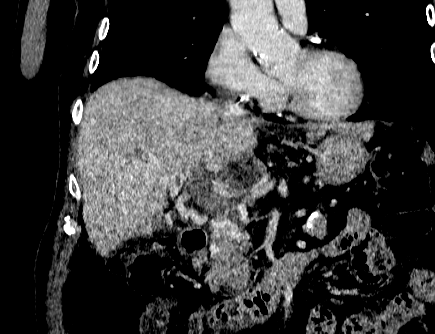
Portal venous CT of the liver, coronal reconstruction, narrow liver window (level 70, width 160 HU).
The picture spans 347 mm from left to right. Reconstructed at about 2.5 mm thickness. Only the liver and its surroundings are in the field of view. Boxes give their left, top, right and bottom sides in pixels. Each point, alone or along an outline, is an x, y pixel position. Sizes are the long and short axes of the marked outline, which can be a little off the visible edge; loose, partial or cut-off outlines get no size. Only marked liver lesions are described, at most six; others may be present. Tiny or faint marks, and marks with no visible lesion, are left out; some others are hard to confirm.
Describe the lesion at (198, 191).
Poorly enhancing, hypoattenuating lesion in the liver. It measures about 45 HU against about 75 HU in the liver around it.
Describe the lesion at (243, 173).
Hypoattenuating lesion in the liver, about 30 x 25 mm. It measures about 25 HU against about 75 HU in the liver around it.